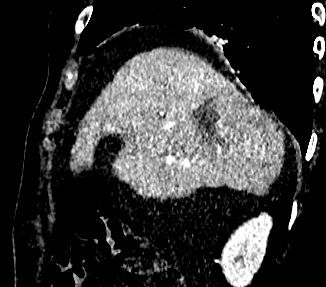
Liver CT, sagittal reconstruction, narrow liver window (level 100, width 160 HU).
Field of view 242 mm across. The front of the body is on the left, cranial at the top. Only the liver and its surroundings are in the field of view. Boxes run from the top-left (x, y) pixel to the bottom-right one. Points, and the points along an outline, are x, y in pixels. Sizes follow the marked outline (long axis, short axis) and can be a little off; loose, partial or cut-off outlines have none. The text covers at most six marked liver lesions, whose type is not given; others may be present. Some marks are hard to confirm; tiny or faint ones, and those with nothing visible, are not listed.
Findings: Hypoattenuating lesion in the right hepatic lobe, about 34 by 20 mm. It measures about 75 HU against about 125 HU in the liver around it. Position: (192, 100) to (219, 145).
Summary: Hypoattenuating lesion in the right hepatic lobe, up to 3.4 cm here.